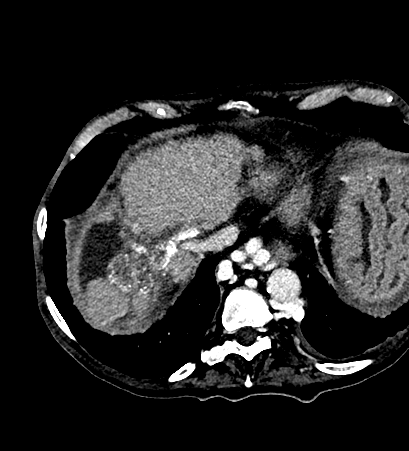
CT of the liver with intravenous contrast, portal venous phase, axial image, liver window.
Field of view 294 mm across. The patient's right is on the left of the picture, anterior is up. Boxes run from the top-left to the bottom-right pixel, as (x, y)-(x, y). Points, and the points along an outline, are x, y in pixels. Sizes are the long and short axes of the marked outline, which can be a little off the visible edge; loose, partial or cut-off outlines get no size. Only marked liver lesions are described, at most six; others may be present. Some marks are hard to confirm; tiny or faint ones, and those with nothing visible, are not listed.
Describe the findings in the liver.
Two focal liver lesions are marked on this slice. (1) 44 by 27 mm faintly hypoattenuating lesion in the right hepatic lobe, outline (156, 250) (163, 250) (165, 252) (162, 265) (166, 279) (162, 284) (144, 286) (138, 289) (122, 289) (117, 287) (112, 282) (111, 277) (108, 273) (108, 263) (112, 259) (118, 257) (127, 257) (133, 253) (150, 254). (2) Hypoattenuating focal lesion in the right lobe, posteriorly, at (119, 323).
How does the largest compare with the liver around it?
Lesion 1 measures about 70 HU against about 85 HU in the liver around it.